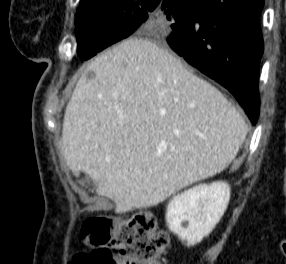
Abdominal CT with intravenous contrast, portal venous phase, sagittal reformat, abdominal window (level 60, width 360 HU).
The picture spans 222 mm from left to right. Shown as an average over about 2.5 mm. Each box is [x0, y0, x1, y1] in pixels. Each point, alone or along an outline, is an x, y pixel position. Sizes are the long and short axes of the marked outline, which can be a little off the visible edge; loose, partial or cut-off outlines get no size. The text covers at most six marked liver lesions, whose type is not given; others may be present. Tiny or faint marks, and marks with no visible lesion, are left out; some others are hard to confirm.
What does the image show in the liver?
There is a hypoattenuating focal lesion in the right liver lobe, toward the front, measuring about 9 mm. At this size it is too small to characterize.
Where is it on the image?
Position: [85, 70, 95, 80].